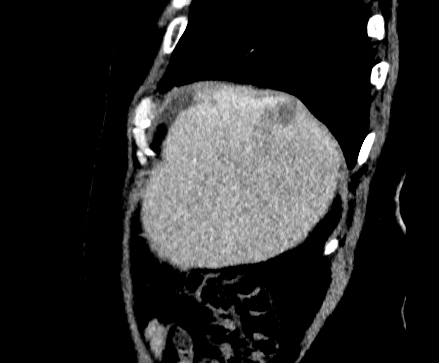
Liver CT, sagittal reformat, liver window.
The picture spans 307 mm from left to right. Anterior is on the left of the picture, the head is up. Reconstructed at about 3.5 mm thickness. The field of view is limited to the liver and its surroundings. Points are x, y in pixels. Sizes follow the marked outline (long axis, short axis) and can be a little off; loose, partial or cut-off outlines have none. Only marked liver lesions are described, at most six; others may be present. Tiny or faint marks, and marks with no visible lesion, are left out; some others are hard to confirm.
- Findings: This plane shows a hypoattenuating lesion in the right hepatic lobe, posteriorly.
- Appearance: It measures about 60 HU against about 90 HU in the liver around it.
- Position: (283, 113).
- Impression: Hypoattenuating lesion in the right hepatic lobe on this plane.